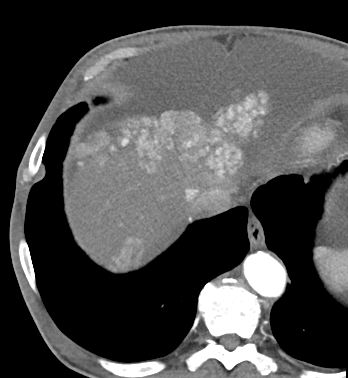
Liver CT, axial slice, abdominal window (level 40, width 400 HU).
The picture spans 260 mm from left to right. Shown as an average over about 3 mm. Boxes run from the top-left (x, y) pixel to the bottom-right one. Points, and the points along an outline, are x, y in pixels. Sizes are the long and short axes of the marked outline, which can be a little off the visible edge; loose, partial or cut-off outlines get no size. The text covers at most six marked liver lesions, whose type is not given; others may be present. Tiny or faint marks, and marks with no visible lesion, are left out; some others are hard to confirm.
On this image: This slice shows three marked liver lesions. (1) Hyperattenuating lesion, 15.5 x 5.1 cm overall, in the liver, within (71, 91) to (270, 180). (2) Hyperattenuating lesion in the right hepatic lobe, at (132, 250). (3) 1.0 x 0.9 cm hyperattenuating lesion in the liver, outline 188,189 194,189 197,192 197,196 195,199 189,200 186,197 186,191. Lesion 1 measures about 85 HU against about 40 HU in the liver around it. Its attenuation is heterogeneous, from about 45 to 130 HU. It may consist of adjoining lesions.
Impression: Multiple liver lesions in both lobes, up to 15.5 cm here. All are hyperattenuating to the liver.